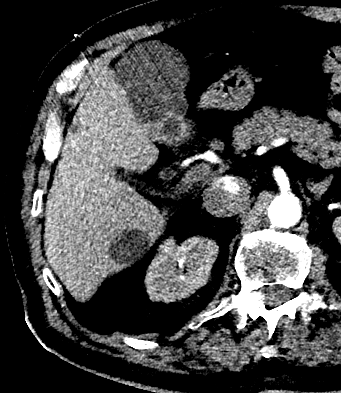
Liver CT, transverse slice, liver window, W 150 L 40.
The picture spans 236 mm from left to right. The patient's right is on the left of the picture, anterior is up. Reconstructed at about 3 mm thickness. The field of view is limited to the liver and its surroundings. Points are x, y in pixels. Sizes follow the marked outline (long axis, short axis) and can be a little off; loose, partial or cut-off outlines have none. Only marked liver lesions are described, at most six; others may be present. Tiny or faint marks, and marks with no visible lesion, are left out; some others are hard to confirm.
- Findings: This slice shows four marked areas, which belong to three liver lesions. (1a) 59 x 51 mm hypoattenuating part in the liver, at (153, 75). (2) Hypoattenuating lesion in the right hepatic lobe, subcapsular, at (130, 245). This slice passes near its upper end. (1b) 14 x 13 mm rounded hypoattenuating part in the liver, at (172, 127). (3) Hypoattenuating focal lesion, 7 mm, in the right liver lobe, anteriorly, subcapsular, at (75, 127).
- Appearance: Part 1a measures about 15 HU against about 50 HU in the liver around it.
- Impression: Multiple liver lesions, up to 5.9 cm here. All are hypoattenuating to the liver.